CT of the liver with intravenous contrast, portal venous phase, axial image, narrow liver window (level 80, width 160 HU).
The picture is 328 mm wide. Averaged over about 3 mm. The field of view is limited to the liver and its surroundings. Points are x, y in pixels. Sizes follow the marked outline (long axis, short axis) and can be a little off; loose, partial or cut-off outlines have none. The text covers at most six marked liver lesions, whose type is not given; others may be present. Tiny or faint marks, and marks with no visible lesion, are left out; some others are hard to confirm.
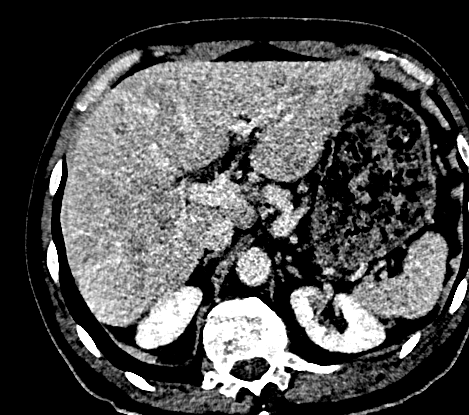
At least six marked liver lesions are seen on this slice. (1) Large lobulated mildly hypoattenuating mass, mostly in the right hepatic lobe, at (135, 218). (2) Lobulated hypoattenuating lesion, in the liver, at (167, 110). (3) Rounded hypoattenuating focal lesion, 13 x 12 mm, in the left hepatic lobe, at (278, 79). (4) Hypoattenuating lesion, 13 x 11 mm, in the left lobe, at (294, 163). (5) Hypoattenuating lesion in the liver, at (180, 137). (6) 5 mm hypoattenuating lesion in the left liver lobe, at (312, 90). Lesion 6 is too small to characterize. Lesion 1 measures about 85 HU against about 100 HU in the liver around it. It may consist of adjoining lesions.